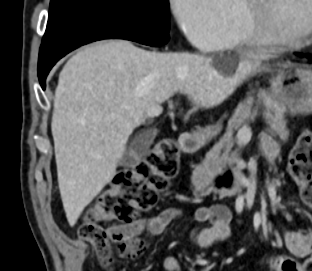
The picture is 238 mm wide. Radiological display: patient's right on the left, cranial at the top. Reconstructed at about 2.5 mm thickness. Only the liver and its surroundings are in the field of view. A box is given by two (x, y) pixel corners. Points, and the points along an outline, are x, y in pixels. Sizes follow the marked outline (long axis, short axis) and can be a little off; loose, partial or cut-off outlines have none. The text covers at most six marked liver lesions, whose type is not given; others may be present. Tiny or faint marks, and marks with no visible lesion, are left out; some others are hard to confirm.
CT of the upper abdomen with intravenous contrast, portal venous phase, coronal reconstruction, soft-tissue window, W 360 L 60.
There is a hypoattenuating lesion in the left hepatic lobe. It is hypoattenuating to the liver parenchyma by about 105 HU (10 versus 115 HU). Its margin is well defined. Location on the image: (226, 65).